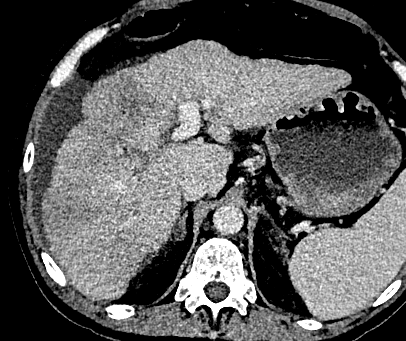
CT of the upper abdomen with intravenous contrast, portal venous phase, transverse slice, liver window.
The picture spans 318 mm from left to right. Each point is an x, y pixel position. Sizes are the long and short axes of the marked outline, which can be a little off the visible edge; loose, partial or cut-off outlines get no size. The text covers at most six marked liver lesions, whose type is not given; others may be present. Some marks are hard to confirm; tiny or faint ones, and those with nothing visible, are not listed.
Description: There is a large lobulated mass lesion with heterogeneous enhancement in the liver. It could be a cluster of lesions or two adjacent lesions that have merged. Location on the image: (123, 106).
Conclusion: Large lobulated mass lesion with heterogeneous enhancement in the liver.